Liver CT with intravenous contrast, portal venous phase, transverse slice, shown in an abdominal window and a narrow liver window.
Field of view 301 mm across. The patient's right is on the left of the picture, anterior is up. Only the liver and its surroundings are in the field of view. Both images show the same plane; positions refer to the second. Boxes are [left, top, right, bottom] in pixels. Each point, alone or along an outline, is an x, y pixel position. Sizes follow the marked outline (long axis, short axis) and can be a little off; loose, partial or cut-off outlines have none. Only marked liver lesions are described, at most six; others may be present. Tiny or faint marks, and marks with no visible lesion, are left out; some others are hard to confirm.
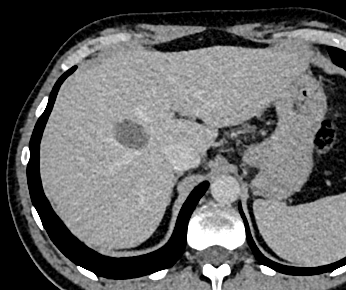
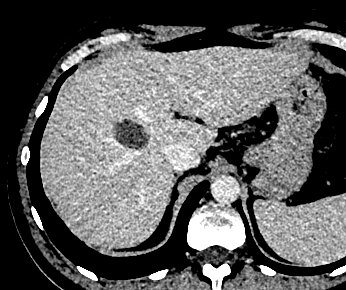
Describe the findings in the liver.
This slice shows an ovoid hypoattenuating lesion mostly in the right hepatic lobe, about 32 x 22 mm.
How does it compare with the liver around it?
It is hypoattenuating to the liver parenchyma by about 70 HU (35 versus 105 HU). It is well circumscribed.
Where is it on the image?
Its outline runs through 123,120 128,120 140,125 143,128 148,136 147,142 145,145 139,148 129,147 121,143 116,138 115,126 118,122.